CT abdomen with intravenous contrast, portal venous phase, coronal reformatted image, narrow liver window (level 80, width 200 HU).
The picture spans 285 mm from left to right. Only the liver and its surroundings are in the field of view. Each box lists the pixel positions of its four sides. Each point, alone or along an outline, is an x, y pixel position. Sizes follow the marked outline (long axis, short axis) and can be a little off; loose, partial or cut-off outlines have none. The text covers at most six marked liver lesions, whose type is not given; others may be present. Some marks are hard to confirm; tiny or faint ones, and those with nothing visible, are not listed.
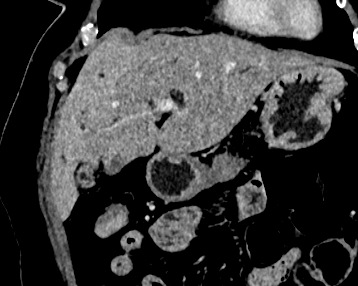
This plane shows an oval poorly enhancing, hypoattenuating focal lesion in the liver, subcapsular, about 16 by 12 mm. It measures about 55 HU against about 90 HU in the liver around it. Its outline runs through (115, 154) (119, 154) (123, 159) (123, 163) (119, 170) (115, 172) (110, 172) (108, 170) (108, 163).